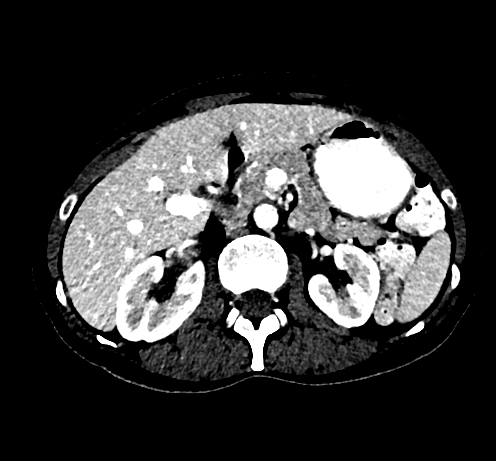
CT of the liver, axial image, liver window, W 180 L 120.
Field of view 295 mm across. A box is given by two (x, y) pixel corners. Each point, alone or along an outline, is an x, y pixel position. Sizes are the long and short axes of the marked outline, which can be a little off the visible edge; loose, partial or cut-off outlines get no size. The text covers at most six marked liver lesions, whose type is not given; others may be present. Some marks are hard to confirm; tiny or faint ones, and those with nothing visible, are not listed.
FINDINGS: No focal liver lesion is marked on this slice. The liver measures about 160 HU.